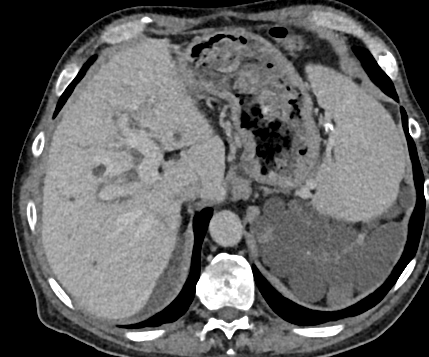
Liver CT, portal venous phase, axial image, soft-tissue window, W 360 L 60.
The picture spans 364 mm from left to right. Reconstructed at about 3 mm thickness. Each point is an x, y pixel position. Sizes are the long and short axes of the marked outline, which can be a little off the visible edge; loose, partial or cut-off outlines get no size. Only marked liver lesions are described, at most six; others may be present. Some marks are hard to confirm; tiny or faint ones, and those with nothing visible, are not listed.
At least four marked liver lesions are seen on this slice. (1) Ovoid hypoattenuating focal lesion, 1.3 x 1.0 cm, in the right lobe, at (98, 171). (2) Hypoattenuating lesion, 0.7 cm, in the liver, at (177, 136). (3) Hypoattenuating lesion, 0.4 cm, in the right hepatic lobe, at (72, 199). (4) Hypoattenuating focal lesion, 0.3 cm, in the right hepatic lobe, posteriorly, at (94, 263). At this size, lesions 3 and 4 are too small to characterize. Lesion 1's attenuation is about 15 HU; the adjacent liver is about 110 HU. Its margin is well defined.